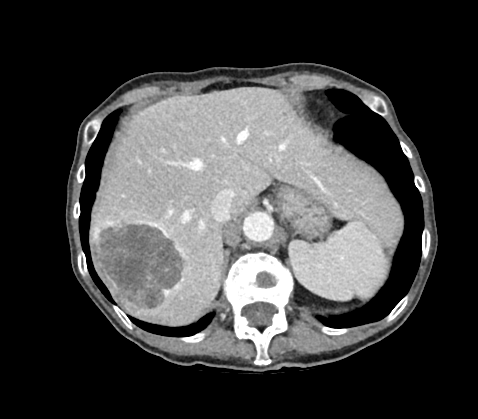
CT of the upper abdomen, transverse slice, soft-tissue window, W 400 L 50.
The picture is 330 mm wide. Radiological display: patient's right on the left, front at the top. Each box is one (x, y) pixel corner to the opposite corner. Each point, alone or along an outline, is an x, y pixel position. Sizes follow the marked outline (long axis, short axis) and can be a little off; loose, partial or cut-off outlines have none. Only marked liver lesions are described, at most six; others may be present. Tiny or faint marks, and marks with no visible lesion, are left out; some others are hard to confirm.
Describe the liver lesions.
Hypoattenuating lesion in the right hepatic lobe, about 64 x 52 mm.
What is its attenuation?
It is hypoattenuating to the liver parenchyma by about 95 HU (50 versus 145 HU). Its attenuation is heterogeneous, from about 25 to 85 HU. It is well defined.
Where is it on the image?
Location on the image: (97, 225) to (182, 306).